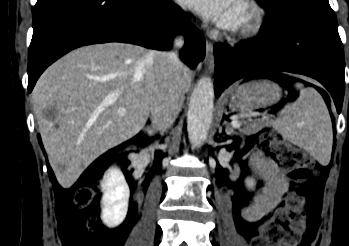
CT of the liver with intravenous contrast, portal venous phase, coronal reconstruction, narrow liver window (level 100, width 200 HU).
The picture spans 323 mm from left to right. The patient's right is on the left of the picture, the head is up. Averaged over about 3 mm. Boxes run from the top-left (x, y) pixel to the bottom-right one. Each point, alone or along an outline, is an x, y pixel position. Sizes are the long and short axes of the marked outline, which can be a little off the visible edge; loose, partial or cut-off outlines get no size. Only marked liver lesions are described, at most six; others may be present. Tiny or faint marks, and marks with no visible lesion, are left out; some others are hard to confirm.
FINDINGS: One marked liver lesion appears as at least two separate parts on this plane. (1a) 16 by 15 mm hypoattenuating part in the right lobe, within (42, 105) to (58, 120). (1b) Hypoattenuating part, 5 mm, in the right lobe, within (55, 123) to (58, 128). Part 1a is hypoattenuating to the liver parenchyma by about 25 HU (80 versus 105 HU).